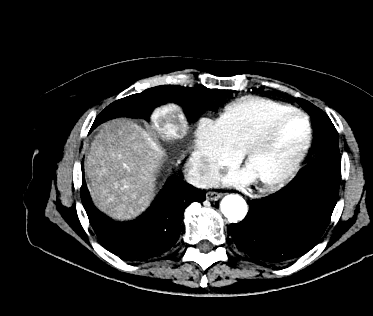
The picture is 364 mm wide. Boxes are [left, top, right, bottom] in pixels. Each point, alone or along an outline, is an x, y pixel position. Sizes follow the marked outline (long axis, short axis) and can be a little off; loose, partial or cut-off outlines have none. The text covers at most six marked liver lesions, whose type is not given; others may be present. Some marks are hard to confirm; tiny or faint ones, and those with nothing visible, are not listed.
Abdominal CT, transverse slice, liver window, W 160 L 50.
Faintly hyperattenuating mass in the liver. This slice passes near its upper end. It measures about 75 HU against about 60 HU in the liver around it. Position: (171, 120).